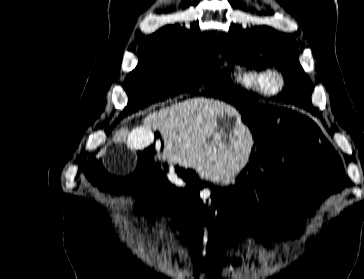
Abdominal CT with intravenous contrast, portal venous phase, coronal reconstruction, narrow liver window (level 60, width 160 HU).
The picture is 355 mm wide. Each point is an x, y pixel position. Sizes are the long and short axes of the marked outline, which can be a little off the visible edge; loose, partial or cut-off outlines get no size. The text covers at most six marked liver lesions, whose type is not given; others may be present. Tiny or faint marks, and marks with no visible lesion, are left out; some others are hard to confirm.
- Findings: Ovoid hypoattenuating mass in the left lobe, about 37 x 24 mm.
- Appearance: Its attenuation is about 45 HU; the adjacent liver is about 80 HU. It is partially enhancing, ranging from about 20 to 85 HU.
- Impression: Ovoid hypoattenuating mass in the left lobe, 3.7 cm on this plane.